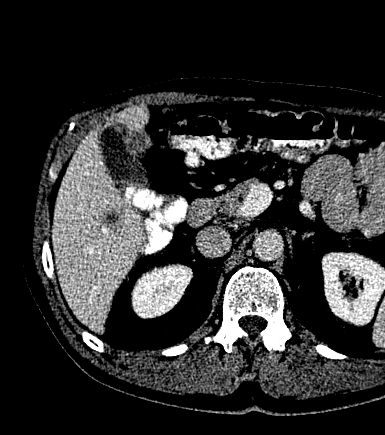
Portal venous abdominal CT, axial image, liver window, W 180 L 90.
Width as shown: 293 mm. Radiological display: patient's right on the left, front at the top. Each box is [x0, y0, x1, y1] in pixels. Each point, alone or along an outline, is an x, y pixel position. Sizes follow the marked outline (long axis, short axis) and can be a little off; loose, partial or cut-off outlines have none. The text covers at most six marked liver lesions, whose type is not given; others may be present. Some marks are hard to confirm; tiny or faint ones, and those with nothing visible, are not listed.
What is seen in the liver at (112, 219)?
Rounded hypoattenuating lesion in the right hepatic lobe, about 16 x 15 mm. Its attenuation is about 65 HU; the adjacent liver is about 110 HU.
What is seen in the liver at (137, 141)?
Poorly enhancing, hypoattenuating lesion in the right lobe, toward the front. It is larger on the slices above. It measures about 55 HU against about 115 HU in the liver around it.